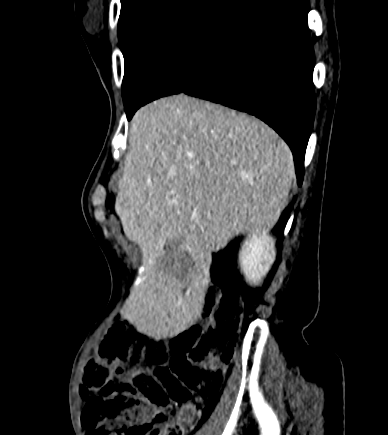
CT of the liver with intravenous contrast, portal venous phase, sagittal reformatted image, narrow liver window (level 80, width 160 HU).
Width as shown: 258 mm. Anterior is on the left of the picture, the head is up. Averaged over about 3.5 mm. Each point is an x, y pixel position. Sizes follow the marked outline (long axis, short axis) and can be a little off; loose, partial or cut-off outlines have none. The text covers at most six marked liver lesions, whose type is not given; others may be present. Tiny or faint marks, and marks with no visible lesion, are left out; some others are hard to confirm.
Description: This plane shows a hypoattenuating mass in the right lobe, about 3.3 x 2.9 cm. It measures about 75 HU against about 95 HU in the liver around it.
Impression: Hypoattenuating mass in the right lobe, up to 3.3 cm here.